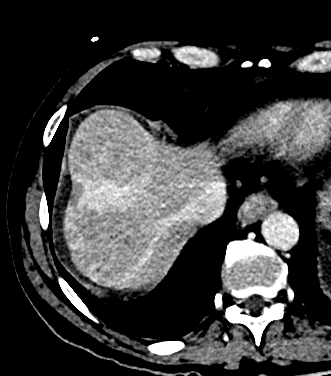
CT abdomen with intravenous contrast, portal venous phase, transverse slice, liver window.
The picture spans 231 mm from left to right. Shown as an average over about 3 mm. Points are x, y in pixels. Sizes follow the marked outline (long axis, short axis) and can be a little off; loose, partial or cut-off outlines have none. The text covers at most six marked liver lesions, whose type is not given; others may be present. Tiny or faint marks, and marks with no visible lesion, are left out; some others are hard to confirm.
Description: This slice shows two marked areas that join into one lesion outside it. (1a) Rounded faintly hypoattenuating part, 58 x 54 mm, in the right liver lobe, at (107, 245). (1b) Round slightly hypoattenuating part, 55 x 52 mm, in the right liver lobe, at (113, 148). Part 1a measures about 95 HU against about 105 HU in the liver around it.